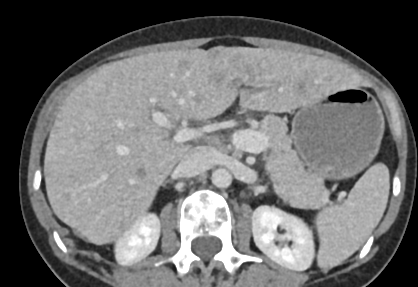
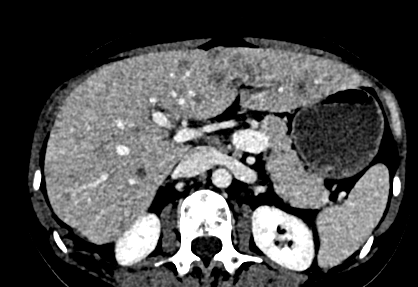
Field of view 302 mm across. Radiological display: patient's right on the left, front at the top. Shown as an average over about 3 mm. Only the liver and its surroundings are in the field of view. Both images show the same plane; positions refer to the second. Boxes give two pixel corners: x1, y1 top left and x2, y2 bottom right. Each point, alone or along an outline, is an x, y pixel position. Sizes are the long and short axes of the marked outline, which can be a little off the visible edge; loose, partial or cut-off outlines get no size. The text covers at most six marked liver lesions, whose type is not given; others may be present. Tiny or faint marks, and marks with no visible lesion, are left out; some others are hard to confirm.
Portal venous CT of the liver, axial image, soft-tissue window, then liver window.
- Findings: There are at least five marked areas on this slice; they are parts of at least four liver lesions. (1a) Hypoattenuating part in the left liver lobe, at (217, 76). (1b) 11 by 7 mm hypoattenuating part in the left hepatic lobe, within x1=241 y1=63 x2=254 y2=74. (2) 10 by 8 mm hypoattenuating lesion in the left lobe, within x1=296 y1=81 x2=306 y2=94. (3) Hypoattenuating lesion, 8 mm, in the right liver lobe, within x1=136 y1=168 x2=145 y2=178. (4) 7 mm hypoattenuating lesion in the left lobe, within x1=179 y1=60 x2=188 y2=67. Lesions 3 and 4 are too small to characterize.
- Appearance: Part 1a's attenuation is about 75 HU; the adjacent liver is about 100 HU. It may consist of adjoining lesions.
- Impression: Multiple liver lesions in both lobes. All are hypoattenuating to the liver.